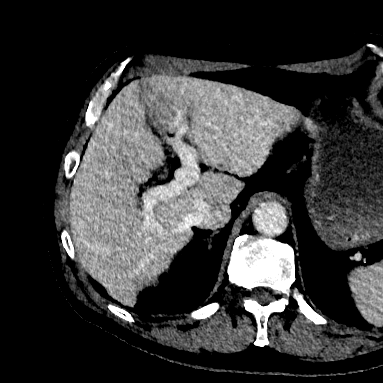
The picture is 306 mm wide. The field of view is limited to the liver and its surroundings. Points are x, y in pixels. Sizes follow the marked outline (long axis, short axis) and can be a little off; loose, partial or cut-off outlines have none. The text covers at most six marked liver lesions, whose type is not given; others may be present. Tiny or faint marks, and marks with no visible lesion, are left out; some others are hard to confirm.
Liver CT with intravenous contrast, portal venous phase, transverse slice, liver window.
A mildly hypoattenuating focal lesion is seen in the liver. It is larger on the slices above. It is hypoattenuating to the liver parenchyma by about 10 HU (75 versus 85 HU). Position: (161, 119).